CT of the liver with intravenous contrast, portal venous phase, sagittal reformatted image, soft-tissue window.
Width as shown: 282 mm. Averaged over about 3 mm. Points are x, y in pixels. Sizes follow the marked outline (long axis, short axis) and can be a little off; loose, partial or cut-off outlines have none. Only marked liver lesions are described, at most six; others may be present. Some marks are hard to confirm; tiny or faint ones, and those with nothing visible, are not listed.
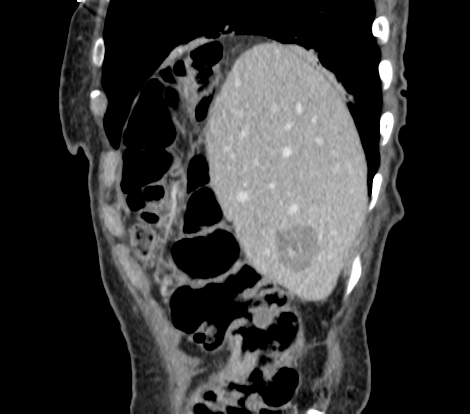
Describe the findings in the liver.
This plane shows a rounded hypoattenuating lesion in the right hepatic lobe, about 29 by 27 mm.
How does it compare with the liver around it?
It is hypoattenuating to the liver parenchyma by about 40 HU (75 versus 115 HU).